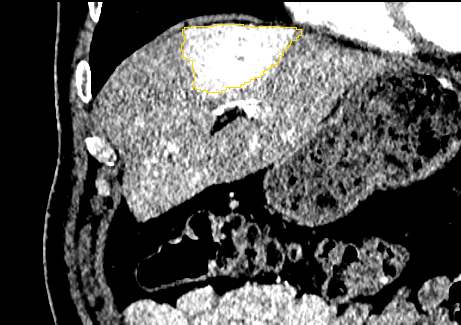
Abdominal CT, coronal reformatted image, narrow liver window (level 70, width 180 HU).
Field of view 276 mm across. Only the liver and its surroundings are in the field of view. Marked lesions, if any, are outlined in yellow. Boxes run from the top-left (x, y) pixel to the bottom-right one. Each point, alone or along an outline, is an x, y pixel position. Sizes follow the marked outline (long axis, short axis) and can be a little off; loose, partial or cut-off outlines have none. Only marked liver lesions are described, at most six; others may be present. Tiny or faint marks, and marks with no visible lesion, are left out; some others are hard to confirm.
Description: This plane shows a hyperattenuating mass in the liver, about 72 by 39 mm. It is heterogeneous.
IMPRESSION: Hyperattenuating mass in the liver, up to 7.2 cm here.